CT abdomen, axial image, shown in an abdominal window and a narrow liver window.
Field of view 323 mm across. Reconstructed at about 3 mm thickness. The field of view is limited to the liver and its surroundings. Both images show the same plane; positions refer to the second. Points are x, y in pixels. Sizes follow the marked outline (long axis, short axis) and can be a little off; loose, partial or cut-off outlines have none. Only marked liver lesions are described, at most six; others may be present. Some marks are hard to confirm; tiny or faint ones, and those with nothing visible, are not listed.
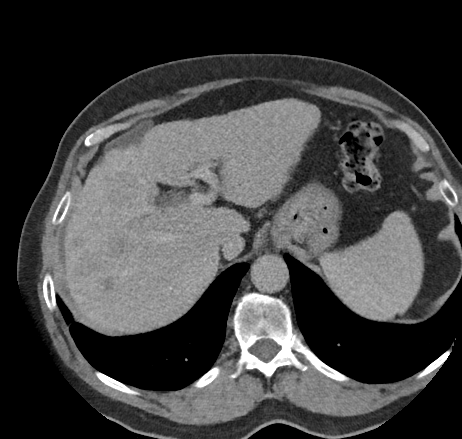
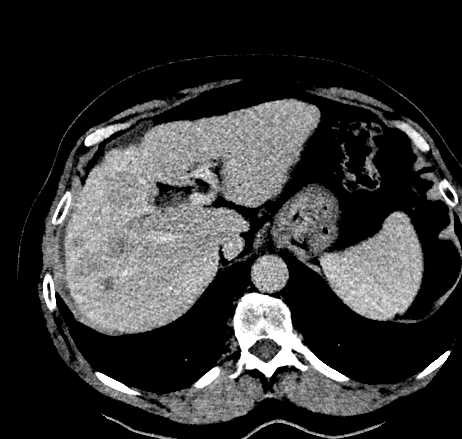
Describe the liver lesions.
This slice shows at least four marked liver lesions. (1) Faintly hypoattenuating lesion, 24 by 24 mm, in the right liver lobe, at (121, 186). (2) 16 by 14 mm round mildly hypoattenuating focal lesion in the right hepatic lobe, at (120, 244). (3) Hypoattenuating lesion in the right hepatic lobe, posteriorly, at (108, 284). It is larger on the slices above. (4) Hypoattenuating lesion, 6 mm, in the right hepatic lobe, at (76, 242). At this size, lesion 4 is too small to characterize.
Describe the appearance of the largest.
Lesion 1 is hypoattenuating to the liver parenchyma by about 15 HU (75 versus 90 HU).